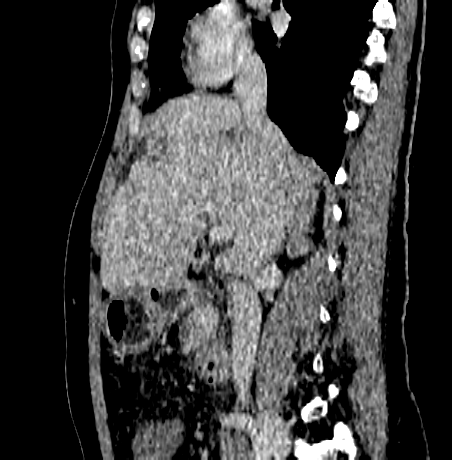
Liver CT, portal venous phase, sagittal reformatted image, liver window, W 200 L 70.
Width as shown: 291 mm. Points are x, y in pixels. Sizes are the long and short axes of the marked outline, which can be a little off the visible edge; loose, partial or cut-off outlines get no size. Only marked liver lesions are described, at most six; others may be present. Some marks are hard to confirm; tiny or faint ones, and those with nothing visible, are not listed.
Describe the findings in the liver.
There is a hypoattenuating lesion in the liver.
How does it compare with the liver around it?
It measures about 70 HU against about 90 HU in the liver around it.
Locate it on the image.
It lies at (158, 149).